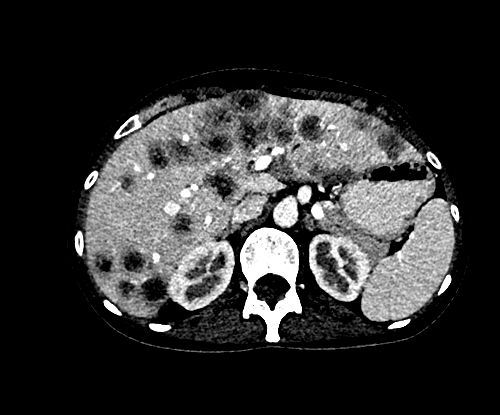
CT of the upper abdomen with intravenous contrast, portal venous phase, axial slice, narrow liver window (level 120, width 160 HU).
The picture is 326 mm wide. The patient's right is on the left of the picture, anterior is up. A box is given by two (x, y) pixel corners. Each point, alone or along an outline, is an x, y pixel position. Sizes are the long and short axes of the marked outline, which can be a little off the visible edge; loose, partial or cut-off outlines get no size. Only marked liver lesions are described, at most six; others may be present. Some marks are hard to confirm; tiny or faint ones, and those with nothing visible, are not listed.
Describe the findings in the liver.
This slice shows seven marked areas, which belong to six liver lesions. (1a) Large hypoattenuating part, in the liver, at (249, 119). (2) Hypoattenuating mass in the right liver lobe, toward the back, 3.9 x 2.5 cm overall, outline (128, 250) (135, 250) (145, 256) (153, 264) (154, 271) (165, 279) (167, 289) (162, 298) (156, 301) (147, 301) (138, 291) (130, 296) (124, 296) (120, 293) (118, 287) (122, 281) (129, 281) (138, 287) (149, 273) (147, 270) (129, 271) (124, 267) (121, 258). (3) Hypoattenuating mass lesion, 4.0 x 1.5 cm overall, in the left hepatic lobe, outline (357, 112) (364, 112) (369, 115) (373, 119) (373, 122) (380, 126) (388, 135) (390, 133) (395, 133) (399, 136) (400, 145) (398, 149) (401, 154) (397, 158) (389, 158) (377, 146) (368, 131) (359, 129) (353, 124) (352, 118). (1b) Hypoattenuating part, 2.2 x 2.0 cm, in the liver, outline (222, 166) (228, 166) (231, 169) (236, 185) (233, 195) (228, 199) (224, 199) (220, 196) (216, 190) (205, 181) (209, 174). (4) 1.5 x 1.3 cm rounded hypoattenuating focal lesion in the right hepatic lobe, outline (177, 214) (183, 214) (190, 219) (191, 229) (188, 233) (181, 235) (174, 231) (172, 221). (5) Poorly enhancing, hypoattenuating focal lesion, 1.4 x 1.1 cm, in the right lobe, posteriorly, outline (99, 253) (108, 257) (111, 261) (111, 267) (107, 272) (99, 271) (94, 265) (94, 257).
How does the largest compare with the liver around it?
Part 1a measures about 95 HU against about 145 HU in the liver around it. It shows heterogeneous contrast enhancement, from about 50 to 140 HU. It could be a cluster of lesions or two adjacent lesions that have merged.